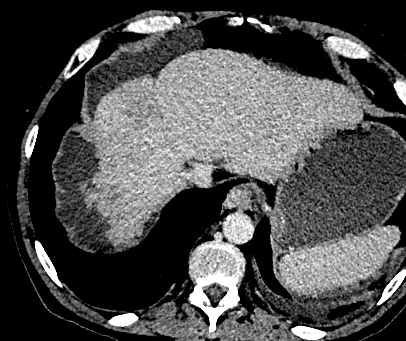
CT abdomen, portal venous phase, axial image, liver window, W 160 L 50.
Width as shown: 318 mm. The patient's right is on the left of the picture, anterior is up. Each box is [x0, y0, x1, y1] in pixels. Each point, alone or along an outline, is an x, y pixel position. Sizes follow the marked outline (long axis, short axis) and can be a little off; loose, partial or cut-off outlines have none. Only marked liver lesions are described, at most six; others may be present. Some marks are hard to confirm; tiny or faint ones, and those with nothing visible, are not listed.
Findings: A mildly hypoattenuating lesion is seen in the liver. This slice passes near its upper end. It is hypoattenuating to the liver parenchyma by about 10 HU (65 versus 75 HU). It lies at (142, 106).
Conclusion: Mildly hypoattenuating lesion in the liver on this slice.